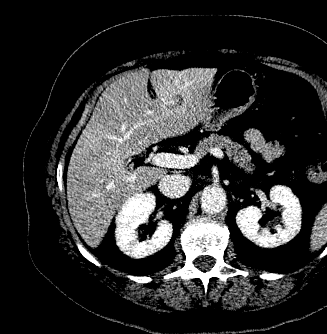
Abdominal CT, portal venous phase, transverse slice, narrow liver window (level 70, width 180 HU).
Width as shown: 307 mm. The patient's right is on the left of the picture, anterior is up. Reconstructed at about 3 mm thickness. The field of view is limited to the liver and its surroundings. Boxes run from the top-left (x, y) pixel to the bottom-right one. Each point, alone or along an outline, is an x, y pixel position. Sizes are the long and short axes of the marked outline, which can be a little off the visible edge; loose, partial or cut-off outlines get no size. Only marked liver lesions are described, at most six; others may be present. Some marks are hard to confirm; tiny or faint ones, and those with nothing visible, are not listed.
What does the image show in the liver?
Hypoattenuating lesion in the left hepatic lobe.
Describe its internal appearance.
It measures about 80 HU against about 100 HU in the liver around it.
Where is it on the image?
Position: (177, 100).